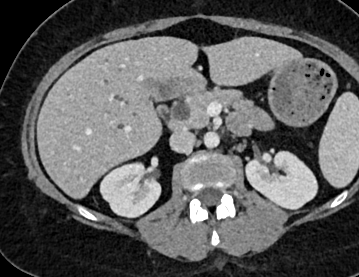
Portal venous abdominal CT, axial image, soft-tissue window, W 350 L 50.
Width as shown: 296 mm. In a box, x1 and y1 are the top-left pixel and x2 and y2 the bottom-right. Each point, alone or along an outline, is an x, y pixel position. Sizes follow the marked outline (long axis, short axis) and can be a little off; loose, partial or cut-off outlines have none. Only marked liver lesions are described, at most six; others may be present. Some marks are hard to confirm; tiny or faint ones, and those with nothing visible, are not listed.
Description: Hypoattenuating lesion in the liver, about 44 by 18 mm. Its attenuation is about 55 HU; the adjacent liver is about 95 HU. It enhances only in part, measuring from about 25 to 80 HU. Location on the image: x1=144 y1=77 x2=196 y2=99.
Summary: Hypoattenuating lesion, 4.4 cm, in the liver.